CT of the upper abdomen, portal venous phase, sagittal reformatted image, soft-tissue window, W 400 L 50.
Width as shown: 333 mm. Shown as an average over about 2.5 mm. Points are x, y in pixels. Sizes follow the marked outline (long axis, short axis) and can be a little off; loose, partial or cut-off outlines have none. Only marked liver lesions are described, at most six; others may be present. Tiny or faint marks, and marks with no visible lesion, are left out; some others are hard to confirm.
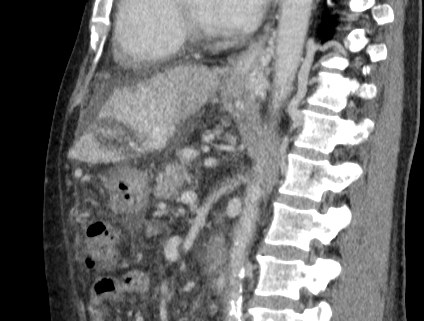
- Findings: An oval hypoattenuating lesion is seen in the left hepatic lobe; it measures about 39 x 25 mm on this plane.
- Appearance: It is hypoattenuating to the liver parenchyma by about 65 HU (40 versus 105 HU). It is partially enhancing, ranging from about 10 to 90 HU. It is well circumscribed.
- Impression: Oval hypoattenuating lesion, 3.9 cm, in the left hepatic lobe.